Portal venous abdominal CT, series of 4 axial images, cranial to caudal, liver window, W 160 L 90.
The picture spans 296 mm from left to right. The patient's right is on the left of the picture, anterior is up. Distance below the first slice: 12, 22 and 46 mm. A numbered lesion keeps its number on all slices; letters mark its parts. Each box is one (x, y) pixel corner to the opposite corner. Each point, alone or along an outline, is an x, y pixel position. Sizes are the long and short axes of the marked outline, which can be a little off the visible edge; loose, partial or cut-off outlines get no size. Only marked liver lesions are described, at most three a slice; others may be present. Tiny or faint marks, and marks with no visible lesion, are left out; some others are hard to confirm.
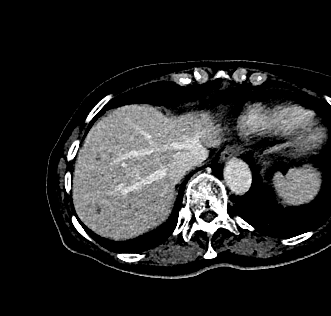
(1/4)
(1) Hypoattenuating lesion in the right liver lobe, toward the back, about 0.5 cm. At this size it is too small to characterize. Location on the image: (96, 208) to (100, 212).
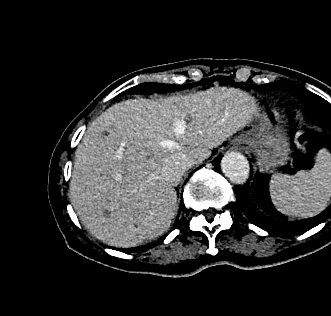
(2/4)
This slice shows two marked liver lesions. (2) Hypoattenuating lesion, 0.6 cm, in the right liver lobe, toward the back, within (104, 210) to (109, 216). (3) 0.5 cm hypoattenuating focal lesion in the right lobe, within (103, 131) to (108, 135). At this size, both are too small to characterize.
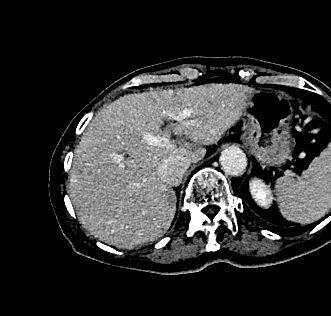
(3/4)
(4) There is a hyperattenuating lesion in the right lobe. Position: (72, 179).
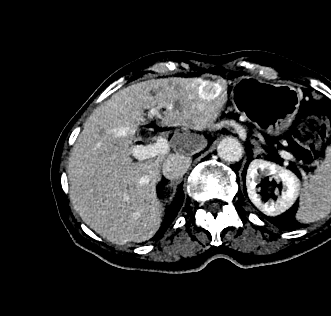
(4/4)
Five marked liver lesions are seen on this slice. (5) 3.3 x 2.0 cm oval hypoattenuating lesion in the liver, within (169, 133) to (205, 154). (6) Slightly hyperattenuating lesion, in the left lobe, at (207, 90). (7) Hypoattenuating focal lesion in the left lobe, at (209, 78). Lesion 5 measures about 75 HU against about 100 HU in the liver around it.
IMPRESSION: More than 15 liver lesions are marked in the scan in both lobes. The largest has a longest axial diameter of 33 mm over all slices, spans 42 mm from top to bottom and holds about 10 mL.